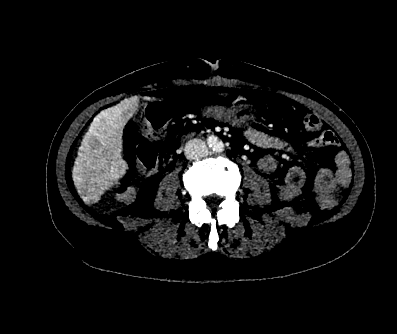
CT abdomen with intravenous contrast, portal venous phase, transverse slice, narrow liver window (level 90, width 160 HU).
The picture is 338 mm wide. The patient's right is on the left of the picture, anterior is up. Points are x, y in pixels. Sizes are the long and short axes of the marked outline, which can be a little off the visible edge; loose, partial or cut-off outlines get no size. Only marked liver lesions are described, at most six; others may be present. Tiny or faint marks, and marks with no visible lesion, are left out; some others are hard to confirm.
Findings: A slightly hyperattenuating focal lesion is seen in the right liver lobe, toward the front. Its attenuation is about 120 HU; the adjacent liver is about 105 HU. It lies at (110, 119).
IMPRESSION: Slightly hyperattenuating focal lesion in the right liver lobe.